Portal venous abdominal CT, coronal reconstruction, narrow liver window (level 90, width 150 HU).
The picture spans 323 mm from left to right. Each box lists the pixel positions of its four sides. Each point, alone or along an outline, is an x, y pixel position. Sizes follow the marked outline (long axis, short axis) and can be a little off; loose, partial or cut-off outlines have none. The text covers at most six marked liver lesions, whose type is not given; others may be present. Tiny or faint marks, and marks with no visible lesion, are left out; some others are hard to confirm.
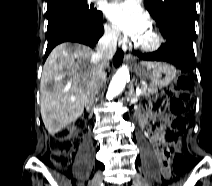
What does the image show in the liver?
This plane shows at least four marked liver lesions. (1) Lobulated slightly hypoattenuating mass mainly in the right lobe, at (83, 68). (2) 2.2 x 1.8 cm hypoattenuating focal lesion in the right liver lobe, outline (50, 79) (52, 79) (55, 81) (55, 86) (52, 92) (46, 91) (44, 88) (44, 83) (45, 83) (46, 81). (3) Rounded slightly hypoattenuating focal lesion, 1.7 x 1.5 cm, in the right hepatic lobe, outline (52, 119) (56, 119) (56, 120) (58, 121) (59, 123) (59, 125) (57, 127) (57, 128) (55, 129) (52, 128) (52, 127) (50, 125) (50, 122) (52, 120). (4) Hypoattenuating lesion, in the right liver lobe, subcapsular, at (72, 46).
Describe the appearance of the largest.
Lesion 1 measures about 90 HU against about 105 HU in the liver around it. It could be a cluster of lesions or two adjacent lesions that have merged.